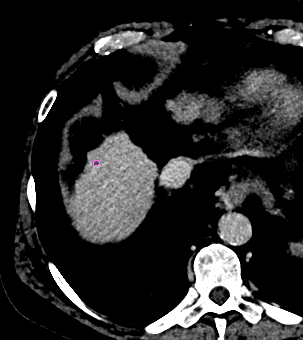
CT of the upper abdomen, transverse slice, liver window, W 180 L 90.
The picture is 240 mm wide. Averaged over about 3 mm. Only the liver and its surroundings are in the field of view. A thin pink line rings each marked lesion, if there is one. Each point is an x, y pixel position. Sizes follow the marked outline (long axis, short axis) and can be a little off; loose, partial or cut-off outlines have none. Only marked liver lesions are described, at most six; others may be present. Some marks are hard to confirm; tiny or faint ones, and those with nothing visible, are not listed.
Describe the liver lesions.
Hypoattenuating focal lesion in the right liver lobe, about 0.4 cm. It is too small to characterize.